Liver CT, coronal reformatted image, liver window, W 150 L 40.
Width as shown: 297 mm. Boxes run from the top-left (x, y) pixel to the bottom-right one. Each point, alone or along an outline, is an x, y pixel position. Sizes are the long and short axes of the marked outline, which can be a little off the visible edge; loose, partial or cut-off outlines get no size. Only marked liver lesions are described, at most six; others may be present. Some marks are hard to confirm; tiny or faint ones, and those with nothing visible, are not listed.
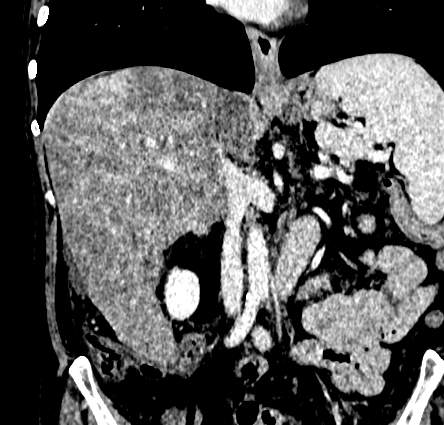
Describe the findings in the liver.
At least two marked liver lesions are seen on this plane. (1) Mildly hypoattenuating mass, in the right hepatic lobe, at (148, 91). (2) 36 by 26 mm ovoid hypoattenuating mass in the liver, within (211, 94) to (249, 146).
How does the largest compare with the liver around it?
Lesion 1's attenuation is about 40 HU; the adjacent liver is about 55 HU.